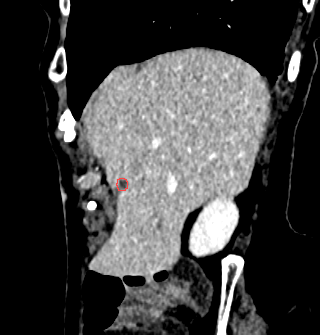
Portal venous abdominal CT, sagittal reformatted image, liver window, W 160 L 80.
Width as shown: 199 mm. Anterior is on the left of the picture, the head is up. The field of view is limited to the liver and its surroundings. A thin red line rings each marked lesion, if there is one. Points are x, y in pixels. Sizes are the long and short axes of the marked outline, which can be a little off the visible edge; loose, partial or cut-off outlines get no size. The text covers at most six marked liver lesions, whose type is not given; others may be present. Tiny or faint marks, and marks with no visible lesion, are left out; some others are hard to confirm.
FINDINGS: There is a hypoattenuating lesion in the right liver lobe, measuring about 7 mm. It is too small to characterize.
Impression: Hypoattenuating lesion, 7 mm, in the right liver lobe.